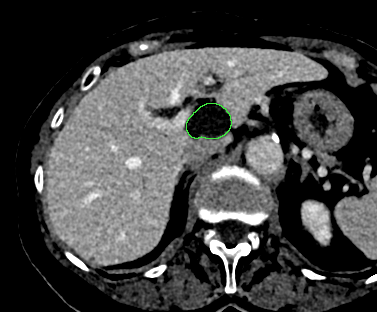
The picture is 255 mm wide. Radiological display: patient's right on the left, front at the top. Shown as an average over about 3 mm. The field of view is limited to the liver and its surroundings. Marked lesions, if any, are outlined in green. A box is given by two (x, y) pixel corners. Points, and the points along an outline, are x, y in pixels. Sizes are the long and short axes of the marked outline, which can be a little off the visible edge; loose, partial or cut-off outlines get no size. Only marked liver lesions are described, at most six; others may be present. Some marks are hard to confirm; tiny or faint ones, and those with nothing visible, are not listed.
Abdominal CT, portal venous phase, transverse slice, liver window.
FINDINGS: This slice shows a hypoattenuating lesion in the liver, about 30 by 24 mm. It is hypoattenuating to the liver parenchyma by about 90 HU (15 versus 105 HU). It is well circumscribed.
Summary: Hypoattenuating lesion, 3.0 cm, in the liver.